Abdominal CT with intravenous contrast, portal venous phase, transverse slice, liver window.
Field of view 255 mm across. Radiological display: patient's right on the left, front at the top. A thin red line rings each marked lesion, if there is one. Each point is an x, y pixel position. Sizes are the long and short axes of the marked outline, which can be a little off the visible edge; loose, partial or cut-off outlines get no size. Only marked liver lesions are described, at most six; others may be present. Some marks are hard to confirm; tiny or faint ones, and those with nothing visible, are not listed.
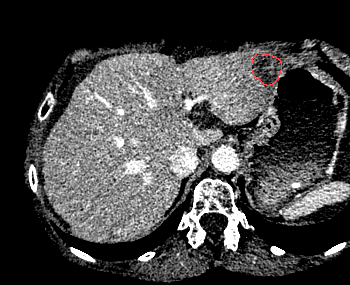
Description: There is a round hypoattenuating lesion in the left liver lobe, measuring about 24 by 21 mm. It is hypoattenuating to the liver parenchyma by about 35 HU (70 versus 105 HU).
Conclusion: Round hypoattenuating lesion in the left liver lobe, up to 2.4 cm here.